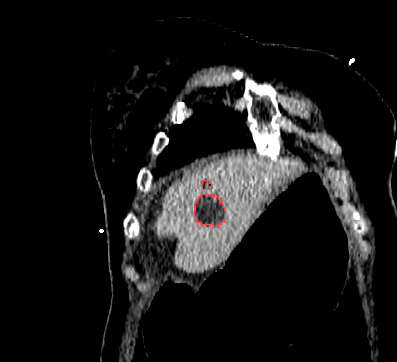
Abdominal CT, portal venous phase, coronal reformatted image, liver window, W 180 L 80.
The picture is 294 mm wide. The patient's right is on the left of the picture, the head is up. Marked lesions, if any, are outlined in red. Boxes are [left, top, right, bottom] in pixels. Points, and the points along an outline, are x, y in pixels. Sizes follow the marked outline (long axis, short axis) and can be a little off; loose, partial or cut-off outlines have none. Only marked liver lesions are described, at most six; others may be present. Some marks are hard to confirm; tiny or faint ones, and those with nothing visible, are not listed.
Two focal liver lesions are marked on this plane. (1) Rounded hypoattenuating lesion, 26 x 22 mm, in the left hepatic lobe, at (208, 210). (2) 6 mm hypoattenuating lesion in the left lobe, at (205, 184). Lesion 2 is too small to characterize. Lesion 1's attenuation is about 35 HU; the adjacent liver is about 100 HU. Its margin is well defined.